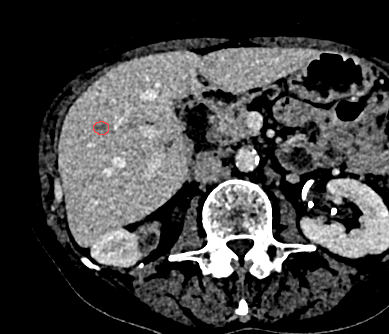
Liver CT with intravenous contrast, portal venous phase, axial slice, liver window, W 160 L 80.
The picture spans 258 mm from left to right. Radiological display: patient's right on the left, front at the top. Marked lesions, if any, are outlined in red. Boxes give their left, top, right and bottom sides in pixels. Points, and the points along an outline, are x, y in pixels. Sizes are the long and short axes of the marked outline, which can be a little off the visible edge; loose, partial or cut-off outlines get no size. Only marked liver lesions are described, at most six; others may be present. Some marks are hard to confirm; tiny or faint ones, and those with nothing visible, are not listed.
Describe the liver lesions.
Hypoattenuating lesion in the right hepatic lobe, about 9 mm. At this size it is too small to characterize.